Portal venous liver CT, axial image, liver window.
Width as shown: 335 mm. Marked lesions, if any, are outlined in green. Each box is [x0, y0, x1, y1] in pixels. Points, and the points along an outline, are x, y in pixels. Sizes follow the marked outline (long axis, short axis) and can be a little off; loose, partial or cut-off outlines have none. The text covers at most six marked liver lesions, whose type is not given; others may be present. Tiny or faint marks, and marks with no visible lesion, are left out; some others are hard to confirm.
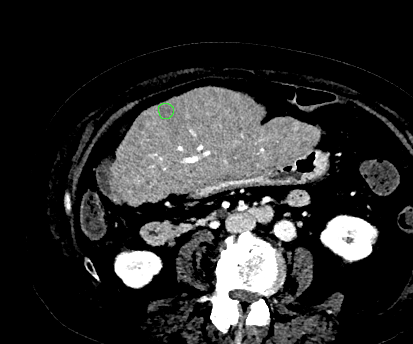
Description: This slice shows a slightly hypoattenuating focal lesion in the liver, about 12 x 11 mm. It is hypoattenuating to the liver parenchyma by about 15 HU (60 versus 75 HU).
Conclusion: Slightly hypoattenuating focal lesion, 1.2 cm, in the liver.